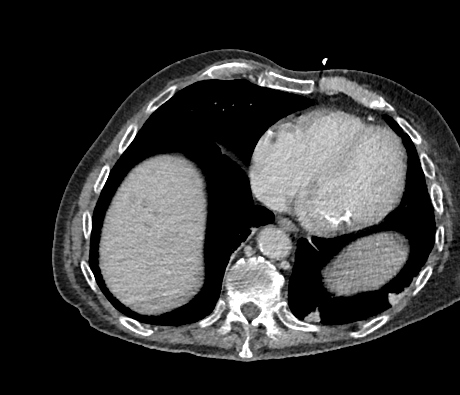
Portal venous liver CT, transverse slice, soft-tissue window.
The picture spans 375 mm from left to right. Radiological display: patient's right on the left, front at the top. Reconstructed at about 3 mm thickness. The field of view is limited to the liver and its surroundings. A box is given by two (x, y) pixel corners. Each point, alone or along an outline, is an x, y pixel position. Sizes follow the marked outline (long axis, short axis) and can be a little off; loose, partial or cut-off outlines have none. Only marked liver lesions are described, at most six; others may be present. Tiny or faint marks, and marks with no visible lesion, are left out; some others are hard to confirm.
A hypoattenuating lesion is seen in the right hepatic lobe; it measures about 0.5 cm on this slice. It is too small to characterize. It lies within (143, 201)-(147, 206).